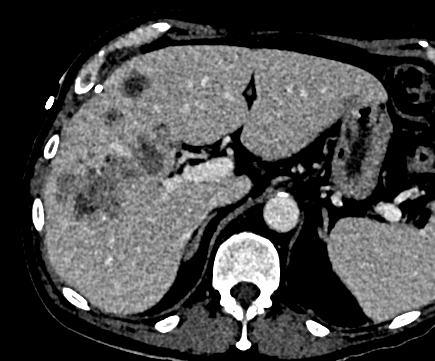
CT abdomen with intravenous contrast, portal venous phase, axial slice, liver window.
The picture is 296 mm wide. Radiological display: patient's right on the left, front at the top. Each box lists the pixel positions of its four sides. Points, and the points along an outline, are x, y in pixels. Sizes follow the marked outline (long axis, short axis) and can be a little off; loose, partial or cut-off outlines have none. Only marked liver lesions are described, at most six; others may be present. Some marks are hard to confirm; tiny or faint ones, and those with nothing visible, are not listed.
Findings: This slice shows four marked liver lesions. (1) Hypoattenuating lesion, 90 x 41 mm overall, mostly in the right hepatic lobe, outline (160, 123) (166, 125) (172, 143) (165, 152) (163, 168) (153, 175) (138, 176) (122, 189) (121, 208) (115, 217) (99, 212) (78, 217) (70, 202) (57, 200) (56, 179) (60, 173) (77, 171) (109, 153) (127, 154) (141, 136) (151, 135). (2) Hypoattenuating, poorly enhancing focal lesion, 19 x 15 mm, in the liver, within left=122, top=71, right=148, bottom=97. (3) 13 x 11 mm hypoattenuating lesion in the right lobe, anteriorly, within left=104, top=109, right=122, bottom=125. (4) 12 x 11 mm round hypoattenuating lesion in the left lobe, within left=343, top=95, right=359, bottom=111. Lesion 1's attenuation is about 80 HU; the adjacent liver is about 110 HU. It shows heterogeneous contrast enhancement, from about 45 to 105 HU. Its outline is notched, as when neighboring lesions touch.
IMPRESSION: Four liver lesions in both lobes, the largest 9.0 cm on this slice. All are hypoattenuating to the liver.